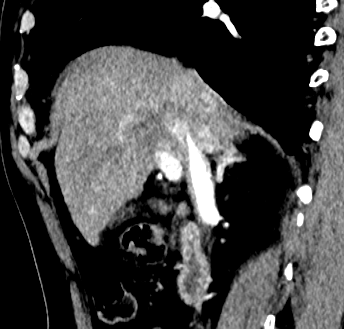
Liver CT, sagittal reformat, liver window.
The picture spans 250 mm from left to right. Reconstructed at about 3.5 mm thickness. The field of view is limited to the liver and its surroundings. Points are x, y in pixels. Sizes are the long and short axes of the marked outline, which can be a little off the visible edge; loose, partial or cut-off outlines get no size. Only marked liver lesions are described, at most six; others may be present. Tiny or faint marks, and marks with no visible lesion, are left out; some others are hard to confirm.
On this image: Hypoattenuating lesion in the liver. It is hypoattenuating to the liver parenchyma by about 25 HU (50 versus 75 HU). Location on the image: (150, 128).
Summary: Hypoattenuating lesion in the liver.